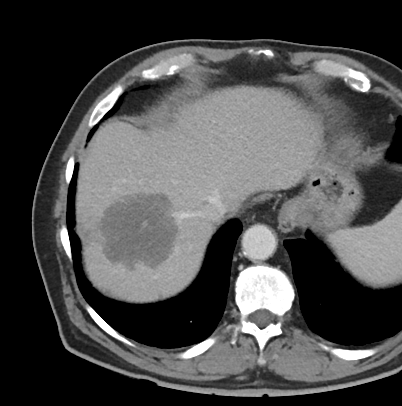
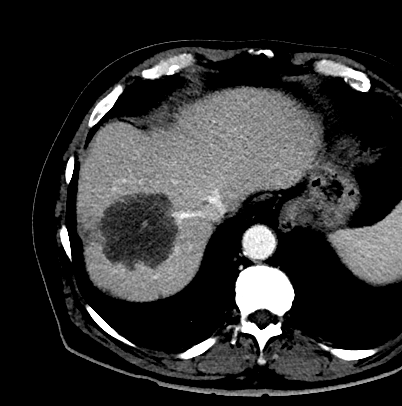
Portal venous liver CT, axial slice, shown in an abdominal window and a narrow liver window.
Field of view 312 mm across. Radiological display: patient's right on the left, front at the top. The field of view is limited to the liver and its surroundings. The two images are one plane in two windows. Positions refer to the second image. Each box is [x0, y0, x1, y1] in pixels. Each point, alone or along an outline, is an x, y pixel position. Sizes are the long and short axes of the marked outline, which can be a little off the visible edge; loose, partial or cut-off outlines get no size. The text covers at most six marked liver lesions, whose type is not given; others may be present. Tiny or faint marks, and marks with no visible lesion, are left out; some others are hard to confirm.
On this image: There is a rounded hypoattenuating mass lesion in the right lobe, measuring about 67 x 60 mm. Its attenuation is about 30 HU; the adjacent liver is about 90 HU. Its bounding box is [97, 194, 177, 269].
IMPRESSION: Rounded hypoattenuating mass lesion in the right lobe, up to 6.7 cm here.